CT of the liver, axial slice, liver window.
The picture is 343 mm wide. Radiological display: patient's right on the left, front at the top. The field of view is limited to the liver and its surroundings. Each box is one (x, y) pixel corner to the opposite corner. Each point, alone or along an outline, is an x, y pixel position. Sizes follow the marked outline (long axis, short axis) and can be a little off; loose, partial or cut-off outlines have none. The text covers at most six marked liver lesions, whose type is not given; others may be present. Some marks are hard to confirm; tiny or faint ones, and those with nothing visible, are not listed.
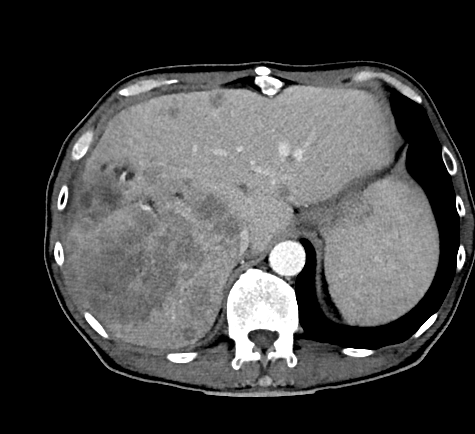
This slice shows at least six marked areas, which belong to at least five liver lesions. (1a) Large lobulated hypoattenuating part, mostly in the right hepatic lobe, at (133, 275). (1b) Hypoattenuating part, 38 by 34 mm, in the right lobe, outline 96,171 104,171 112,175 115,185 122,195 123,205 102,219 93,222 90,221 81,210 78,204 78,195 81,184. (2) 11 by 10 mm hypoattenuating lesion in the left lobe, outline 215,93 220,93 223,97 222,103 218,107 212,106 209,102 210,96. (3) 9 mm hypoattenuating focal lesion in the right lobe, outline 186,328 192,328 194,330 195,334 193,338 187,339 184,336 183,331. (4) 9 mm hypoattenuating lesion in the left lobe, outline 281,186 287,187 289,191 289,194 286,197 281,197 278,193 278,190. (5) Hypoattenuating lesion, in the liver, at (173, 111). This slice passes near its upper end. Lesions 3 and 4 are too small to characterize. Part 1a measures about 60 HU against about 80 HU in the liver around it. It could be a cluster of lesions or two adjacent lesions that have merged.